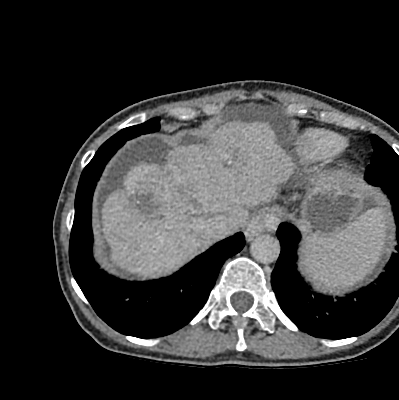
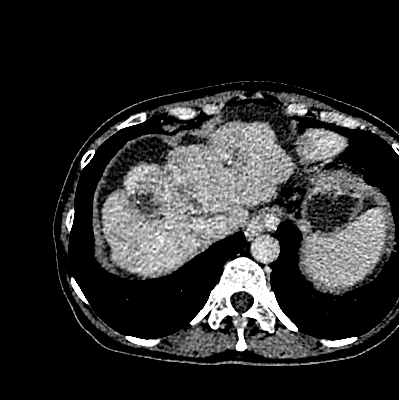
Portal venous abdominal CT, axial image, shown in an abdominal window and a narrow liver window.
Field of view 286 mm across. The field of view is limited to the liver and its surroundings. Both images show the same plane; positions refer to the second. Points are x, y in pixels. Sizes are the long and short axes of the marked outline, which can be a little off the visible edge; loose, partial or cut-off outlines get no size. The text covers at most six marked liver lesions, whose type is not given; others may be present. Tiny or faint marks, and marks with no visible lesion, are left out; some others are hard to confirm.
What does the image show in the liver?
This slice shows a mass with heterogeneous contrast enhancement in the liver.
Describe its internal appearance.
It enhances only in part, measuring from about 35 to 105 HU.
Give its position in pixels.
Location on the image: (161, 191).